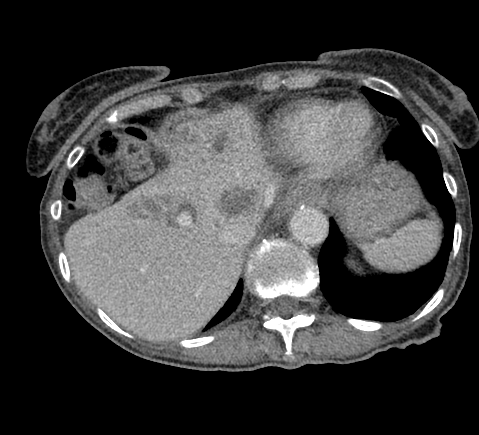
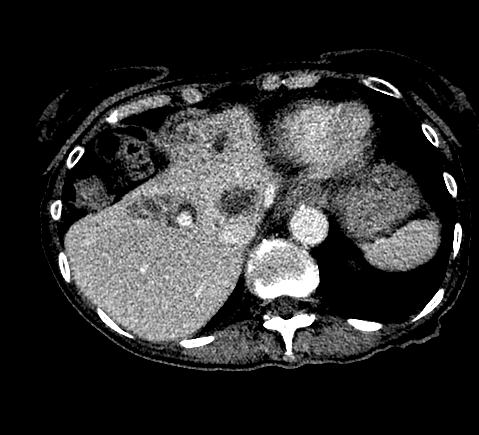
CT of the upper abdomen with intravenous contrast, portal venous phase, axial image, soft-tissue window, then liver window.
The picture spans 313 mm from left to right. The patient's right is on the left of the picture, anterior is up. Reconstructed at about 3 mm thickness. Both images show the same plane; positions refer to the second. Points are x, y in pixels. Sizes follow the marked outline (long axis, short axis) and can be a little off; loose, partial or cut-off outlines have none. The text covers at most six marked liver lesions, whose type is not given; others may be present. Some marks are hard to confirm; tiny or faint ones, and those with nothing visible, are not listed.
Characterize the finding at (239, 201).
Poorly enhancing, hypoattenuating lesion in the liver, about 28 x 20 mm. Its attenuation is about 50 HU; the adjacent liver is about 105 HU.
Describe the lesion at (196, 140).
Mass lesion with heterogeneous enhancement in the liver. It enhances only in part, measuring from about 35 to 105 HU.